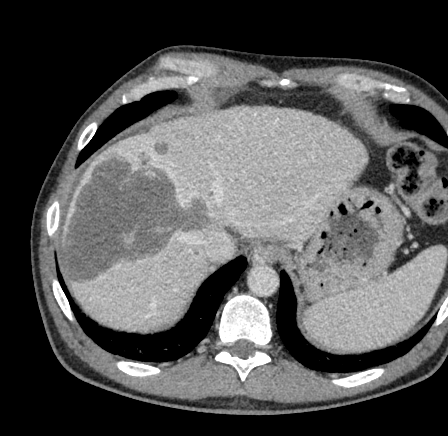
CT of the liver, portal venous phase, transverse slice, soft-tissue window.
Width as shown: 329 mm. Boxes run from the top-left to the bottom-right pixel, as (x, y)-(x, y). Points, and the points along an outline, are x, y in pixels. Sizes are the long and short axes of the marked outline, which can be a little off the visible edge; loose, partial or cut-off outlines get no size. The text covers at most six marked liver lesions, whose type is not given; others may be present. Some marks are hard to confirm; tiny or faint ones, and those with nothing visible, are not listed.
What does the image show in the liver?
This slice shows two marked liver lesions. (1) 116 by 77 mm hypoattenuating mass mainly in the right lobe, outline (110, 158) (127, 162) (133, 170) (163, 172) (174, 186) (177, 203) (186, 207) (193, 199) (202, 200) (212, 222) (204, 229) (174, 230) (153, 254) (132, 260) (121, 259) (92, 278) (70, 280) (61, 266) (60, 249) (75, 203) (94, 167). (2) Round hypoattenuating, poorly enhancing lesion, 10 by 9 mm, in the liver, within (155, 143)-(167, 153).
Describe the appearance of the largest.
Lesion 1 measures about 30 HU against about 120 HU in the liver around it. Its margin is well defined.